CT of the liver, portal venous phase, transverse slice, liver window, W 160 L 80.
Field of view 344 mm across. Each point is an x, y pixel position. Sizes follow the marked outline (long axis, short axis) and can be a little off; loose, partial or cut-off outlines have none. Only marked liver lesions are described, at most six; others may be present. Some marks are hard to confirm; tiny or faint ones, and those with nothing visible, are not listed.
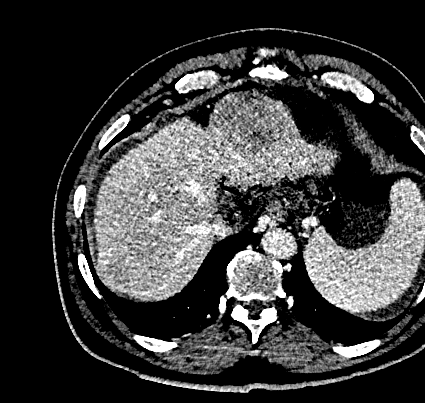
On this image: There is a round hypoattenuating mass in the left liver lobe, abutting the liver capsule, measuring about 61 x 52 mm. Its attenuation is about 80 HU; the adjacent liver is about 100 HU.
Impression: Round hypoattenuating mass, 6.1 cm, in the left liver lobe.